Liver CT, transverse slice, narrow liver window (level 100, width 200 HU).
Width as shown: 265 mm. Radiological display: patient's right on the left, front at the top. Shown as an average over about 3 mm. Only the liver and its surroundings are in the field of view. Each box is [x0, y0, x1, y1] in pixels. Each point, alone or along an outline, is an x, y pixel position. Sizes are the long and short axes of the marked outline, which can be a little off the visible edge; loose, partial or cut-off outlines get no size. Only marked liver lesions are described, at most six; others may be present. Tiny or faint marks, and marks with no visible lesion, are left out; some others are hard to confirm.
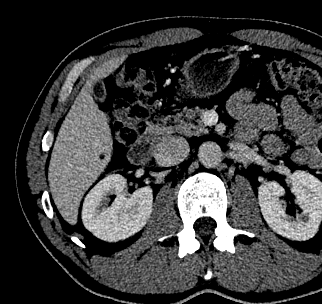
Hypoattenuating lesion in the right hepatic lobe, about 0.6 cm. At this size it is too small to characterize. Position: [99, 153, 105, 159].